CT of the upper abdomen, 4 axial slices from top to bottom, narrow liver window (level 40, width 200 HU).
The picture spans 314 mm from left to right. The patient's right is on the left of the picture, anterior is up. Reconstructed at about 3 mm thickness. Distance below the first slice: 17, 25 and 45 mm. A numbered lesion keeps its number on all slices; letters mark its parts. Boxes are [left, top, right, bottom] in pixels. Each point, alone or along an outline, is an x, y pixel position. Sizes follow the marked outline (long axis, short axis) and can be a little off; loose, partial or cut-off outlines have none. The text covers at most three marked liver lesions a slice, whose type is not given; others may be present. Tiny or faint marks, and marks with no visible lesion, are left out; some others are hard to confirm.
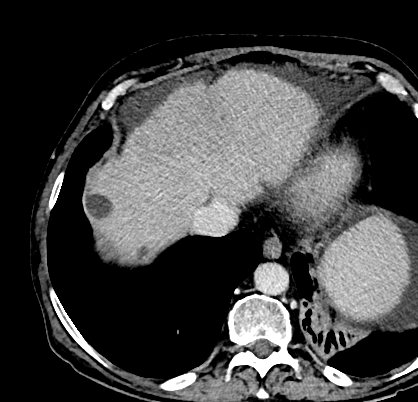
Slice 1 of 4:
Two marked liver lesions are seen on this slice. (1) Round hypoattenuating lesion, in the right liver lobe, at (99, 207). This slice passes near its upper end. (2) 6 mm hypoattenuating lesion in the right hepatic lobe, within [139, 248, 146, 254]. At this size, lesion 2 is too small to characterize. Lesion 1's attenuation is about 5 HU; the adjacent liver is about 70 HU. It is well circumscribed.
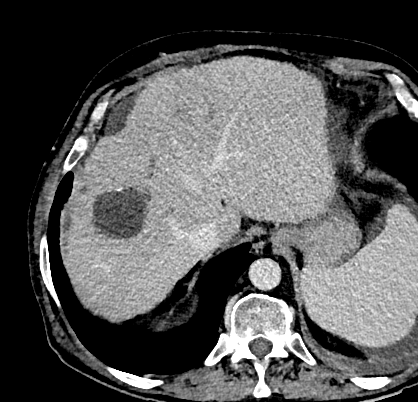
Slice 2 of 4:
(1) There is a hypoattenuating lesion in the right lobe, measuring about 48 by 38 mm. It is hypoattenuating to the liver parenchyma by about 60 HU (5 versus 65 HU). It is well defined. Position: [92, 187, 150, 238].
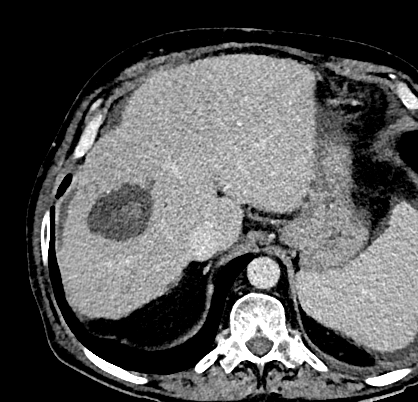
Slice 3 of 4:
(1) Oval hypoattenuating focal lesion in the right hepatic lobe, about 53 by 40 mm. Its attenuation is about 10 HU; the adjacent liver is about 65 HU. Its margin is well defined. Location on the image: [88, 183, 152, 240].
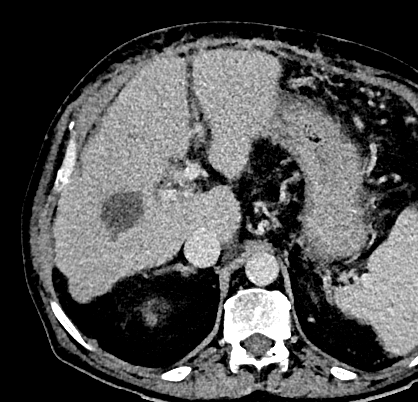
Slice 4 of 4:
(1) Hypoattenuating lesion in the right liver lobe, about 37 by 30 mm. It is hypoattenuating to the liver parenchyma by about 50 HU (15 versus 65 HU). It lies within [100, 192, 143, 234].
Summary: These slices show two marked liver lesions in the right lobe. The largest is 5.0 x 4.3 x 6.2 cm in extent (transverse x anteroposterior x craniocaudal), about 53 mL.